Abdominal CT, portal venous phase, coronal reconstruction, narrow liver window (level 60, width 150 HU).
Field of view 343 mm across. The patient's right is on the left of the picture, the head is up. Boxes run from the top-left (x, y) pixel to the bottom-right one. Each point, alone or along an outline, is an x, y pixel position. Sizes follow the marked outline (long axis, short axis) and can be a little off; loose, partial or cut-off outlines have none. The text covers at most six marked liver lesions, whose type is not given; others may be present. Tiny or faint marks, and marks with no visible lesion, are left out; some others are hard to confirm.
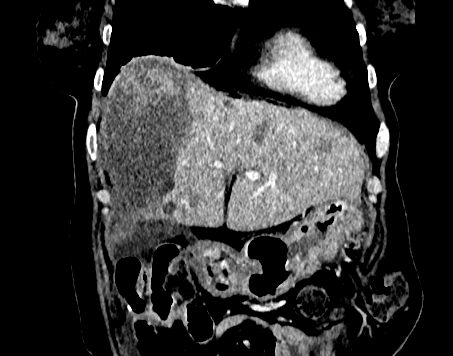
- Findings: This plane shows five marked areas, which belong to three liver lesions. (1a) 120 by 67 mm hypoattenuating, poorly enhancing part in the liver, outline 141,59 168,61 185,71 190,79 186,98 191,113 191,123 187,138 177,156 174,185 170,192 159,201 139,209 119,211 112,196 112,178 100,163 98,146 103,128 105,104 116,83 124,82 128,78 129,66. (2) 15 by 10 mm oval poorly enhancing, hypoattenuating lesion in the left lobe, outline 263,123 267,124 266,134 262,139 256,140 254,138 255,128 257,125. (1b) 11 by 10 mm rounded hypoattenuating part in the liver, outline 165,202 175,203 175,209 171,213 165,213 163,210 162,206. (3) 10 by 9 mm round hypoattenuating lesion in the left lobe, outline 321,141 326,141 330,145 328,151 322,152 318,149 318,145. (1c) 8 by 6 mm hypoattenuating part in the left hepatic lobe, within (224, 99) to (232, 106).
- Appearance: Part 1a's attenuation is about 40 HU; the adjacent liver is about 70 HU.
- Impression: Multiple liver lesions, up to 12.0 cm here. All are hypoattenuating to the liver.